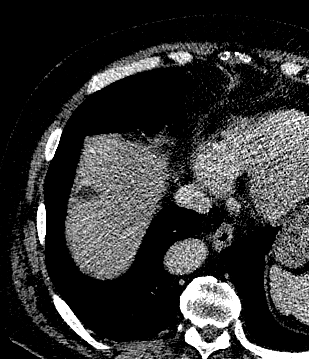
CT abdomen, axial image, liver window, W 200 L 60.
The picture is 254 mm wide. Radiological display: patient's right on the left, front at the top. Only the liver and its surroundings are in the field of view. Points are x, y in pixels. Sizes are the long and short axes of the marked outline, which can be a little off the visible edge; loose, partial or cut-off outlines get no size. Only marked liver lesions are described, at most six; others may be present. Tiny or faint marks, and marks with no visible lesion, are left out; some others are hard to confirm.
Findings: There is an ovoid hypoattenuating lesion in the right liver lobe, measuring about 20 by 14 mm. Its attenuation is about 10 HU; the adjacent liver is about 60 HU.
Summary: Ovoid hypoattenuating lesion in the right liver lobe, 2.0 cm on this slice.